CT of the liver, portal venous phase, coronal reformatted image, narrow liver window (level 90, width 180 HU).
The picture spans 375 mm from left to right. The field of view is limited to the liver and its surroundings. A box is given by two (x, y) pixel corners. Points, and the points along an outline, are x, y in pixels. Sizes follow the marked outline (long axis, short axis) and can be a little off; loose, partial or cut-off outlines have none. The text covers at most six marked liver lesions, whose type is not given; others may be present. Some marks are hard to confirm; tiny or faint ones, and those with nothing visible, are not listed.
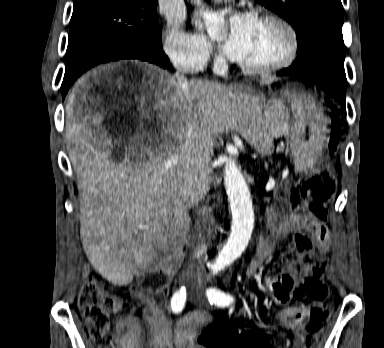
Round hypoattenuating mass mostly in the right hepatic lobe, subcapsular, about 119 by 99 mm. Its attenuation is about 55 HU; the adjacent liver is about 100 HU. It is partially enhancing, ranging from about 20 to 90 HU. Outline: (115, 61) (146, 63) (165, 74) (185, 96) (186, 136) (178, 153) (163, 163) (143, 169) (114, 163) (87, 140) (86, 131) (75, 116) (77, 90) (98, 81) (91, 79) (91, 68) (106, 68).